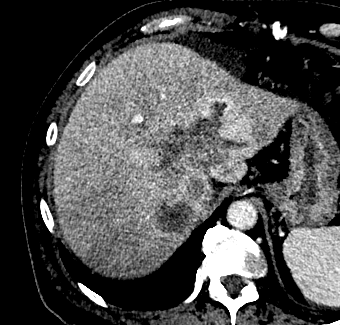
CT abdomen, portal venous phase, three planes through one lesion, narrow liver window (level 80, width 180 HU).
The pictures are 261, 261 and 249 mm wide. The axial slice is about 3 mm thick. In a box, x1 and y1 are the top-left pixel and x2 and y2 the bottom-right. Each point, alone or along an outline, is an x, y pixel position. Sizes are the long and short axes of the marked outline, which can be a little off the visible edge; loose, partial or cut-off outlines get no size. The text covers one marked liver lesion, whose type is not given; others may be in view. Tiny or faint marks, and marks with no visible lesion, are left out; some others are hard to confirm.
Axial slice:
A hypoattenuating focal lesion is seen in the left liver lobe. It is hypoattenuating to the liver parenchyma by about 25 HU (70 versus 95 HU). Location on the image: (261, 132).
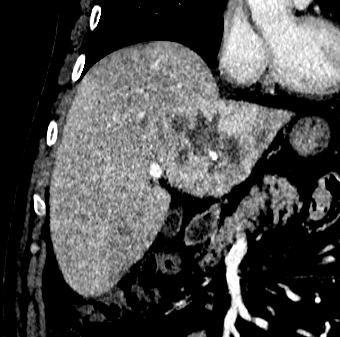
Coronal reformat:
Location on the image: (260, 132).
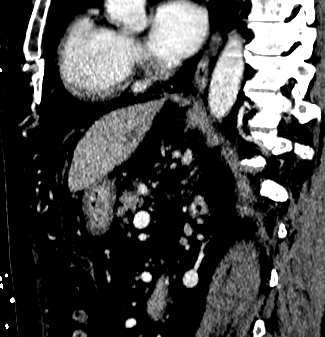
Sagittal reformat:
Location on the image: (130, 134).
IMPRESSION: Hypoattenuating focal lesion in the left liver lobe.